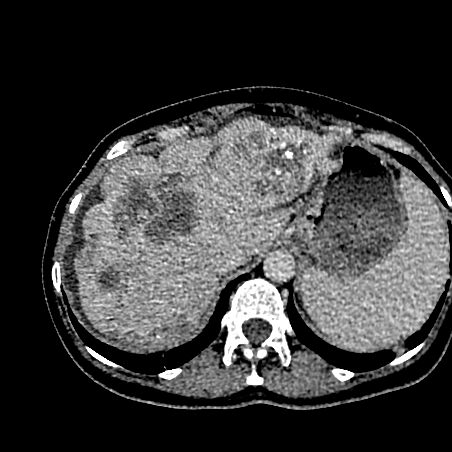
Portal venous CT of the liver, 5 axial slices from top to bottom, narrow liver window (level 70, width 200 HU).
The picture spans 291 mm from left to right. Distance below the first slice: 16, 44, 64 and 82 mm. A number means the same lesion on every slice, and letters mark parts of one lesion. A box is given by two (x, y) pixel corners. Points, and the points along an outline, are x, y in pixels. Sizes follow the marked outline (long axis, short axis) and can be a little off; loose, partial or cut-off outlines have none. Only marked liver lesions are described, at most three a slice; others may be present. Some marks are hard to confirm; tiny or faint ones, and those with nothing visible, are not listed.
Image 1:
There are at least three marked areas on this slice; they are parts of at least two liver lesions. (1a) Hypoattenuating part, 6.2 x 5.4 cm, mainly in the right lobe, within (112, 161)-(198, 245). (2) Lobulated hypoattenuating lesion mostly in the left hepatic lobe, at (282, 176). (1b) 1.8 x 1.7 cm round hypoattenuating, poorly enhancing part in the right liver lobe, within (95, 267)-(120, 293). Part 1a measures about 55 HU against about 95 HU in the liver around it. It is partially enhancing, ranging from about 25 to 95 HU.
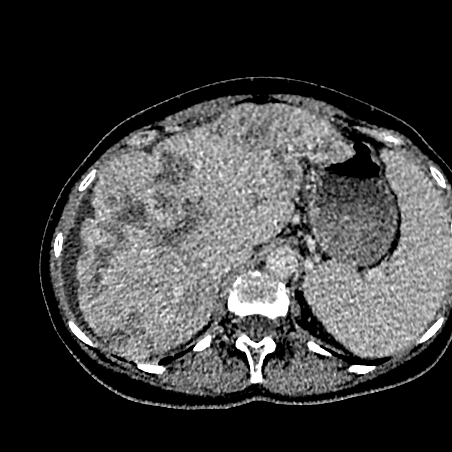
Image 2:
This slice shows at least two marked liver lesions. (1) Large hypoattenuating mass mainly in the right lobe, at (129, 211). (2) Hypoattenuating lesion, in the left liver lobe, at (256, 129). Lesion 1 measures about 60 HU against about 90 HU in the liver around it. It enhances only in part, measuring from about 30 to 95 HU.
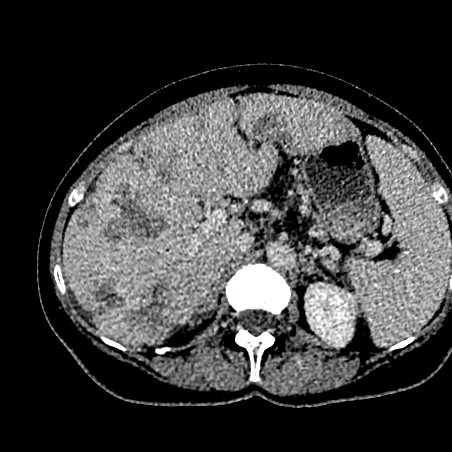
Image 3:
There are at least five marked areas on this slice; they are parts of at least three liver lesions. (1a) 4.1 x 3.3 cm hypoattenuating part in the right liver lobe, within (103, 187)-(165, 241). (3a) Hypoattenuating part in the right lobe, at (153, 312). (2) Hypoattenuating mass, in the left hepatic lobe, at (271, 128). Part 1a is hypoattenuating to the liver parenchyma by about 35 HU (60 versus 95 HU). It enhances only in part, measuring from about 30 to 95 HU.
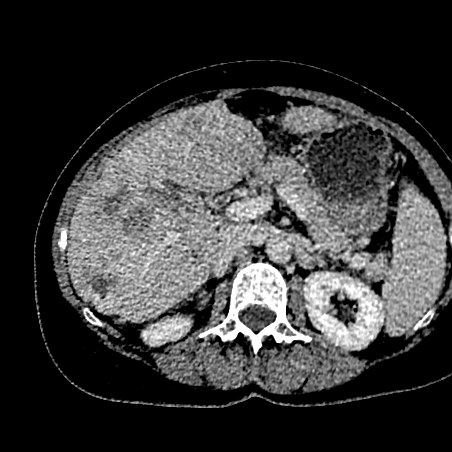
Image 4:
This slice shows three marked liver lesions. (1) Hypoattenuating lesion in the right lobe, at (139, 219). It is larger on the slices above. (3) Oval hypoattenuating, poorly enhancing focal lesion in the right liver lobe, at (102, 286). (4) Hypoattenuating focal lesion, in the liver, at (197, 256). This slice passes near its upper end. Lesion 1 measures about 65 HU against about 90 HU in the liver around it. It is partially enhancing, ranging from about 30 to 95 HU.
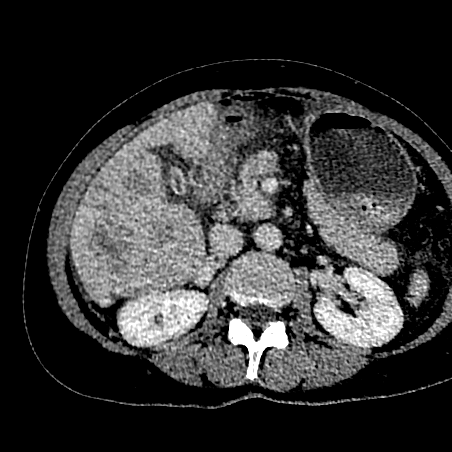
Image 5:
This slice shows two marked liver lesions. (3) Hypoattenuating lesion in the right lobe, at (117, 249). (5) Slightly hypoattenuating lesion, in the right lobe, at (161, 234). Lesion 3's attenuation is about 65 HU; the adjacent liver is about 90 HU. It is partially enhancing, ranging from about 35 to 95 HU.
Summary: Five marked liver lesions are seen on these slices in both lobes.